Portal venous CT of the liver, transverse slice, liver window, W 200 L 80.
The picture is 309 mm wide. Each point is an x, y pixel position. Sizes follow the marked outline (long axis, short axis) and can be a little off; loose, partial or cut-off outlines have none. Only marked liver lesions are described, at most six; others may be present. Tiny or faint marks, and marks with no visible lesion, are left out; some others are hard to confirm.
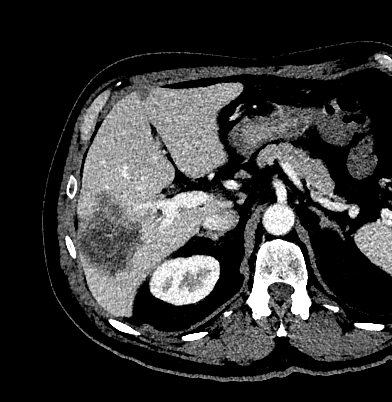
Findings: There is a hypoattenuating, poorly enhancing mass in the right liver lobe, measuring about 6.6 x 5.2 cm. Its attenuation is about 50 HU; the adjacent liver is about 110 HU.
Conclusion: Hypoattenuating, poorly enhancing mass in the right liver lobe, up to 6.6 cm here.